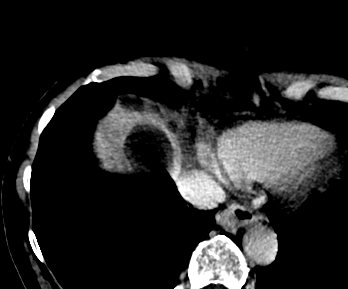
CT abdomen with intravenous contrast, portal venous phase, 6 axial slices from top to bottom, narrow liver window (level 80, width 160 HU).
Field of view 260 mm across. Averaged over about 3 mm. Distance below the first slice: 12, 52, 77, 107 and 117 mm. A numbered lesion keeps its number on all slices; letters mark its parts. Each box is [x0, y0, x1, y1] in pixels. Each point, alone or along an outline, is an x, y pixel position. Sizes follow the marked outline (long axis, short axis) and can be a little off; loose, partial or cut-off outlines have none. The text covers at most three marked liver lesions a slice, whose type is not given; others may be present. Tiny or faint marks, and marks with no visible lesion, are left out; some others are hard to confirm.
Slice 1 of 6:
(1) This slice shows a hypoattenuating lesion in the liver. Its attenuation is about 0 HU; the adjacent liver is about 80 HU. It lies at (145, 141).
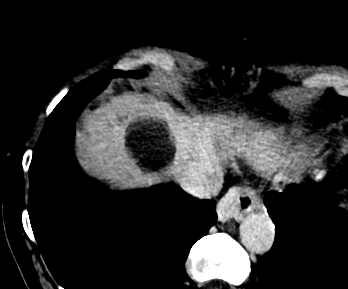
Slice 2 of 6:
(1) This slice shows a hypoattenuating lesion in the liver, about 44 by 36 mm. It measures about 10 HU against about 95 HU in the liver around it. It lies within [126, 117, 174, 171].
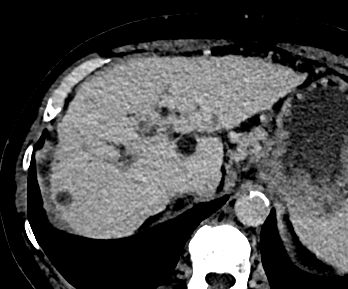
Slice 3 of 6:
At least two marked liver lesions are seen on this slice. (2) 17 by 16 mm rounded hypoattenuating lesion in the liver, within [176, 134, 196, 155]. (3) Hypoattenuating lesion, 12 by 10 mm, in the right lobe, posteriorly, within [56, 191, 71, 204]. Lesion 2 measures about 15 HU against about 95 HU in the liver around it. Its margin is well defined.
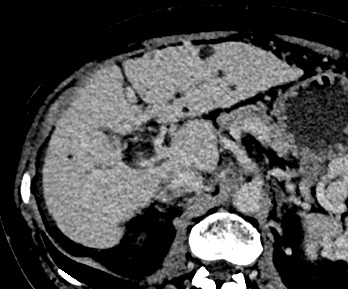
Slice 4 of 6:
Five focal liver lesions are marked on this slice. (4) Hypoattenuating lesion, 12 by 10 mm, in the left lobe, subcapsular, within [199, 45, 213, 59]. (5) 6 mm hypoattenuating focal lesion in the left liver lobe, within [217, 70, 223, 77]. (6) 6 mm hypoattenuating focal lesion in the left hepatic lobe, within [229, 85, 235, 90]. Lesions 5 and 6 are too small to characterize. Lesion 4's attenuation is about 20 HU; the adjacent liver is about 95 HU. It is well defined.
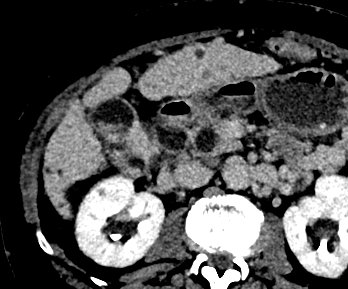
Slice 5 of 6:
This slice shows four marked liver lesions. (7) 8 mm hypoattenuating lesion in the left liver lobe, within [195, 49, 203, 58]. (8) 5 mm hypoattenuating lesion in the right lobe, within [57, 169, 62, 175]. (9) Hypoattenuating lesion, 5 mm, in the right liver lobe, within [45, 168, 51, 173]. Lesions 7, 8 and 9 are too small to characterize.
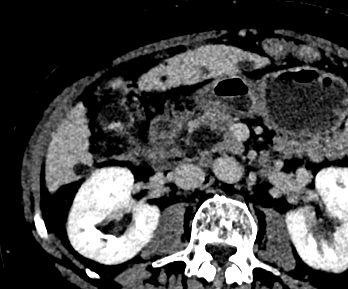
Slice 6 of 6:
Four marked liver lesions are seen on this slice. (10) 12 by 10 mm hypoattenuating lesion in the right lobe, within [73, 163, 88, 175]. (11) Oval hypoattenuating focal lesion, 12 by 8 mm, in the left lobe, subcapsular, within [239, 61, 253, 71]. (12) Hypoattenuating lesion, 7 mm, in the left liver lobe, within [201, 67, 208, 74]. Lesion 10 is hypoattenuating to the liver parenchyma by about 80 HU (15 versus 95 HU). It is well circumscribed.
IMPRESSION: More than 15 liver lesions are marked in the scan in both lobes.